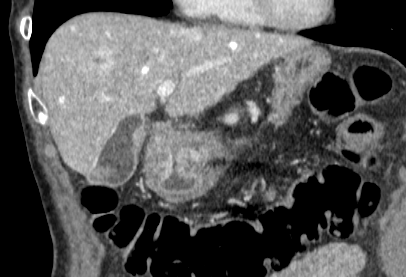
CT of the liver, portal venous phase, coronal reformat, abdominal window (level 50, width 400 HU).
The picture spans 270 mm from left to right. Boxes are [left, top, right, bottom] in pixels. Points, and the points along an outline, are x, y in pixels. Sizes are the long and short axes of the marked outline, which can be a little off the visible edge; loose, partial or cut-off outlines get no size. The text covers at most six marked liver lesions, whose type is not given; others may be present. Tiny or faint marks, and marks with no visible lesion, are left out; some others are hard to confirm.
FINDINGS: There is a hyperattenuating lesion in the right lobe, measuring about 1.8 x 1.6 cm. Its attenuation is about 150 HU; the adjacent liver is about 120 HU. Outline: 100,45 105,45 110,48 112,53 112,64 107,70 104,71 96,70 90,61 92,51.
Conclusion: Hyperattenuating lesion, 1.8 cm, in the right lobe.